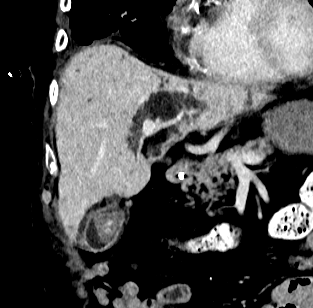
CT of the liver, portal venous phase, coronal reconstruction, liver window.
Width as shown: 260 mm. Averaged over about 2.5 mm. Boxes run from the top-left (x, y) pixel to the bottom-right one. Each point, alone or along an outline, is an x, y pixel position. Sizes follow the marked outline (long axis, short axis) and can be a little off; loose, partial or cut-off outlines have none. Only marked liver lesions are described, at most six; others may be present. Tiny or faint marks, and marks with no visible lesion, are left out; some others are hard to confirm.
One marked liver lesion appears as two separate parts on this plane. (1a) Hypoattenuating part in the liver, at (178, 110). (1b) Hypoattenuating part, in the liver, at (157, 150).